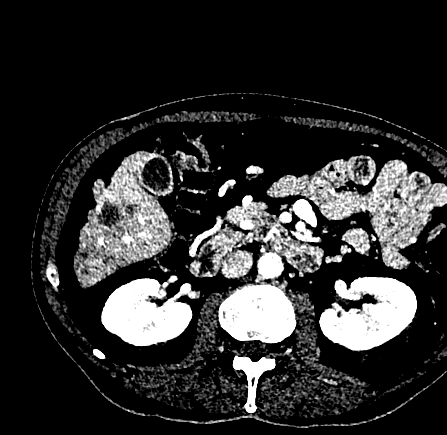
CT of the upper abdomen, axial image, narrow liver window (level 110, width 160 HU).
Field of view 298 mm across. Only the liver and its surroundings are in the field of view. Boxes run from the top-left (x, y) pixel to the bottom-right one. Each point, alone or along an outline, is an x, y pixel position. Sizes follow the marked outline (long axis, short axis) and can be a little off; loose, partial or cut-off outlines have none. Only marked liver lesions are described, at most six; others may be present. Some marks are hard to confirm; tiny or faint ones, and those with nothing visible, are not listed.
This slice shows two marked liver lesions. (1) Rounded hypoattenuating lesion, 1.6 x 1.5 cm, in the right hepatic lobe, within (98, 202) to (120, 225). (2) Hypoattenuating lesion in the right lobe, at (130, 208). Lesion 1 measures about 45 HU against about 130 HU in the liver around it.